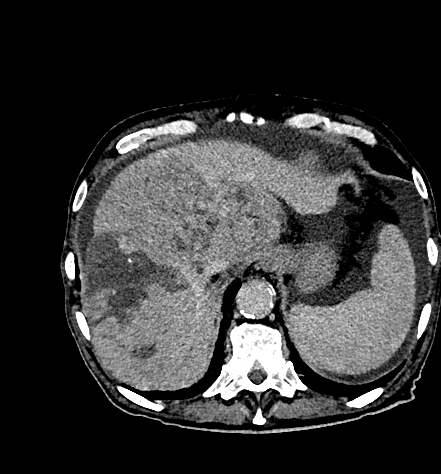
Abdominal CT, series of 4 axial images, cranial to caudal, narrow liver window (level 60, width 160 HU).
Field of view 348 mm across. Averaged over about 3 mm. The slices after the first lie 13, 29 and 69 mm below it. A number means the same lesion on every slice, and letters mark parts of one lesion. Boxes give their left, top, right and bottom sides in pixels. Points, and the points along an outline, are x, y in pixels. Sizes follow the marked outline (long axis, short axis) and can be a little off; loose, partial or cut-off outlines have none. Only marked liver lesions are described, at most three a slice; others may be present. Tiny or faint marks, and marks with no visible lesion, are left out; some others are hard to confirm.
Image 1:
This slice shows at least two marked liver lesions. (1) 136 by 84 mm heterogeneous mass lesion mostly in the right hepatic lobe, within left=83, top=233, right=203, bottom=389. (2) Large heterogeneous mass lesion, in the liver, at (251, 222). Lesion 1's attenuation is heterogeneous, from about 20 to 80 HU.
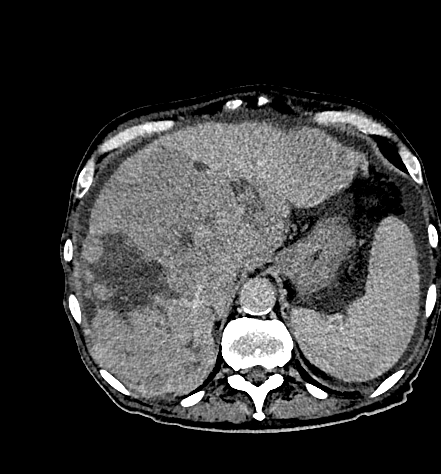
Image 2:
(1) Heterogeneous lesion mainly in the right lobe, about 139 by 88 mm. Its bounding box is left=80, top=232, right=200, bottom=395.
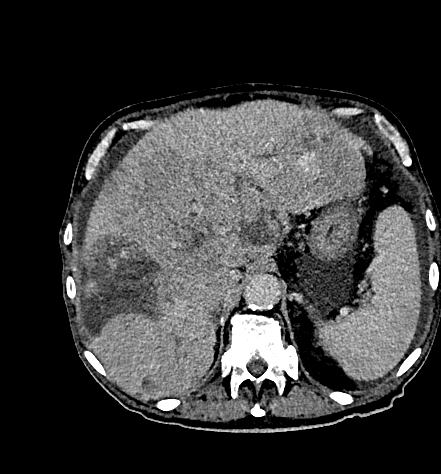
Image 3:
This slice shows at least four marked liver lesions. (1) 136 by 84 mm heterogeneous lesion mainly in the right lobe, within left=77, top=235, right=211, bottom=393. (2) Large heterogeneous mass, in the liver, at (228, 200). (3) Hypoattenuating lesion, in the liver, at (217, 314). Lesion 1 is heterogeneous, ranging from about 20 to 80 HU.
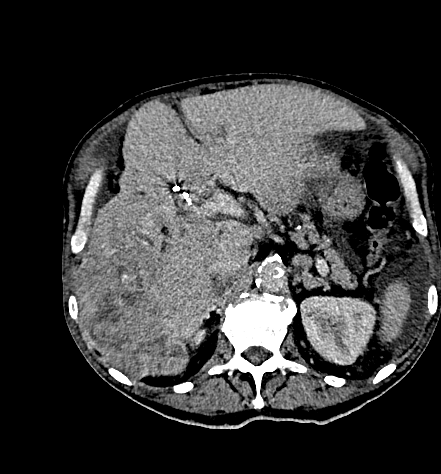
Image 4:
This slice shows at least two marked liver lesions. (1) Large lobulated heterogeneous lesion, in the right liver lobe, at (130, 257). (4) Hypoattenuating lesion in the liver, at (219, 284). Lesion 1 may consist of adjoining lesions.
Impression: Five marked liver lesions are seen on these slices in both lobes.